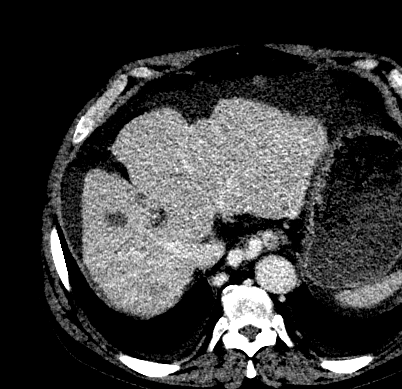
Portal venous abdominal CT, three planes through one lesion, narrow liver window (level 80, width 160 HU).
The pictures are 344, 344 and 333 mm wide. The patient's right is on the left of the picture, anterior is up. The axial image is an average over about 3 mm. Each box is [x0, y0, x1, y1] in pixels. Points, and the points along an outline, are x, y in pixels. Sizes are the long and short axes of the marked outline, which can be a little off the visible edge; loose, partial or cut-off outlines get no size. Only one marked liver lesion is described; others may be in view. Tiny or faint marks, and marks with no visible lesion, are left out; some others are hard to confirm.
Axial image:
There is an ovoid hypoattenuating, poorly enhancing lesion in the liver, measuring about 1.9 x 1.3 cm. Its attenuation is about 50 HU; the adjacent liver is about 100 HU. Location on the image: [106, 212, 126, 226].
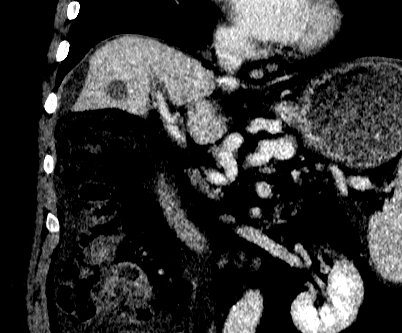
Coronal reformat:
2.0 x 1.8 cm. Position: [106, 79, 127, 100].
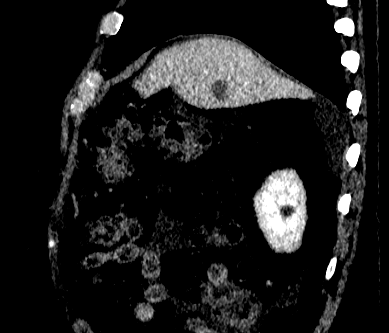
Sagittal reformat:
1.9 x 1.4 cm. Its bounding box is [212, 79, 227, 100].
IMPRESSION: The lesion has a longest axial diameter of 19 mm over all slices, spans 19 mm from top to bottom and holds about 2.4 mL.